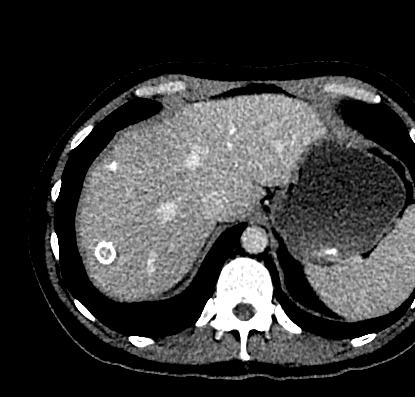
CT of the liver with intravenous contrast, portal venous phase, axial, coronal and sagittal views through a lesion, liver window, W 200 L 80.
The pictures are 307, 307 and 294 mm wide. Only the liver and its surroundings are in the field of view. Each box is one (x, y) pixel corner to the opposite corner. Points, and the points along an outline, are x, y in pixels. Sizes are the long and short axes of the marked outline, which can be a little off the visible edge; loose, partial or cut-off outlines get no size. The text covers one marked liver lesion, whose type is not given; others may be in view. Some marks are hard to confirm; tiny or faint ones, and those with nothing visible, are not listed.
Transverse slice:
Rounded hyperattenuating lesion in the right liver lobe, toward the back, about 15 by 15 mm. It measures about 140 HU against about 95 HU in the liver around it. It lies within (94, 244) to (113, 263).
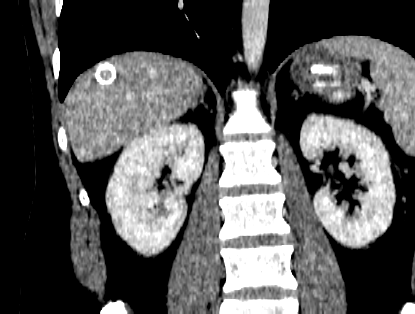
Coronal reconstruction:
17 by 15 mm. It lies within (94, 62) to (113, 83).
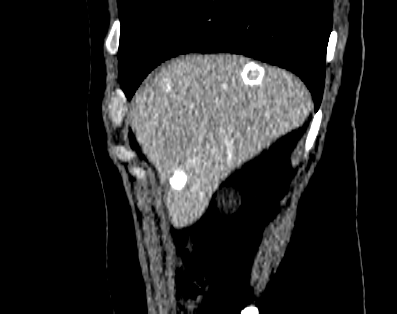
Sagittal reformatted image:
17 by 15 mm. Its bounding box is (244, 62) to (263, 83).
Summary: The lesion has a longest axial diameter of 15 mm over all slices, spans 16 mm from top to bottom and holds about 1.9 mL.